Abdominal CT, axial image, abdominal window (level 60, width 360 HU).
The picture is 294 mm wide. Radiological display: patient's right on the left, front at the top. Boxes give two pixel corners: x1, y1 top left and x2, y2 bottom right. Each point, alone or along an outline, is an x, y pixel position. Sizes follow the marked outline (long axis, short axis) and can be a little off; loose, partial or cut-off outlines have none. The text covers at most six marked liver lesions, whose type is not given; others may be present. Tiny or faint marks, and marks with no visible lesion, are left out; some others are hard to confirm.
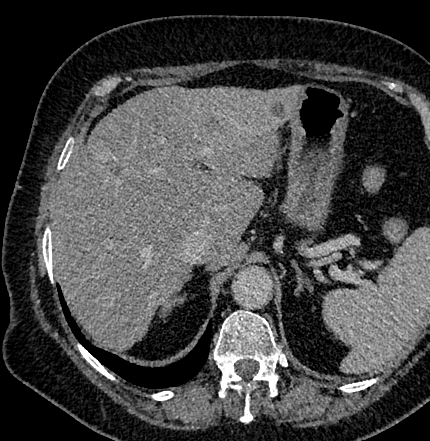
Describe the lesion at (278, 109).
Rounded hypoattenuating lesion in the left liver lobe, about 10 x 9 mm. It measures about 25 HU against about 65 HU in the liver around it.
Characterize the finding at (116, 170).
Hypoattenuating focal lesion in the right lobe, about 6 mm. It is too small to characterize.